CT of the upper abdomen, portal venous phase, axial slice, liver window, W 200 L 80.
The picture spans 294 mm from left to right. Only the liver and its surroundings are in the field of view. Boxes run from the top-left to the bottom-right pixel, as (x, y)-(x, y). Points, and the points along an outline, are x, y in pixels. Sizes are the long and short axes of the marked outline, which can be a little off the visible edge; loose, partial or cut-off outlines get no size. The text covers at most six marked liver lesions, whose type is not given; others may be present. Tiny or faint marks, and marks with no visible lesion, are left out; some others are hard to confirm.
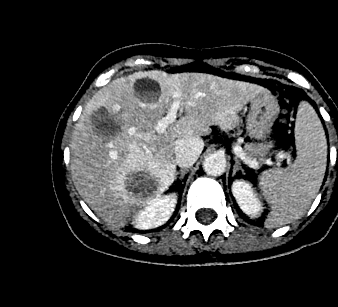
Three marked liver lesions are seen on this slice. (1) Lesion with heterogeneous enhancement mainly in the right lobe, at (147, 179). (2) Hypoattenuating, poorly enhancing mass lesion, 3.0 x 2.4 cm, in the right liver lobe, outline (100, 107) (104, 107) (114, 113) (117, 115) (121, 121) (121, 131) (117, 135) (110, 138) (105, 138) (97, 135) (92, 130) (90, 116) (95, 110). (3) Rounded hypoattenuating lesion, 2.6 x 2.2 cm, in the liver, outline (145, 77) (154, 80) (159, 85) (160, 94) (157, 100) (154, 102) (143, 102) (135, 95) (134, 84) (136, 80). Lesion 1 ranges from about 40 to 140 HU.